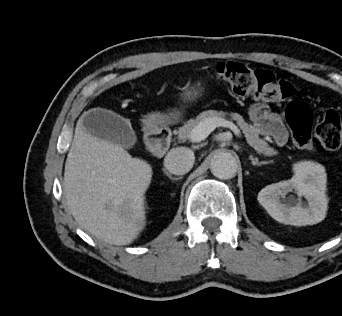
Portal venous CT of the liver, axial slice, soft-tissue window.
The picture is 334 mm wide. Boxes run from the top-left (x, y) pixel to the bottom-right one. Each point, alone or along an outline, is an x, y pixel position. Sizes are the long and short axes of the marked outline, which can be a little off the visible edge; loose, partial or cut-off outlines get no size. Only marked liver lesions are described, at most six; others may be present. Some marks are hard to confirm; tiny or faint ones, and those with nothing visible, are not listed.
Description: This slice shows a hypoattenuating mass in the right hepatic lobe, about 42 by 23 mm overall. Its attenuation is about 70 HU; the adjacent liver is about 90 HU. It may consist of adjoining lesions. Its outline runs through 126,198 132,199 133,207 135,211 134,216 137,220 141,221 141,225 137,225 134,221 125,222 117,215 114,210 109,211 104,208 104,204 109,201 115,206 117,206.
Summary: Hypoattenuating mass in the right hepatic lobe, up to 4.2 cm here.